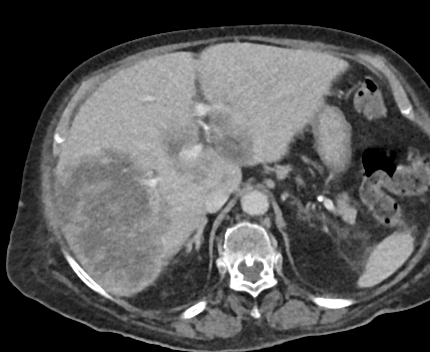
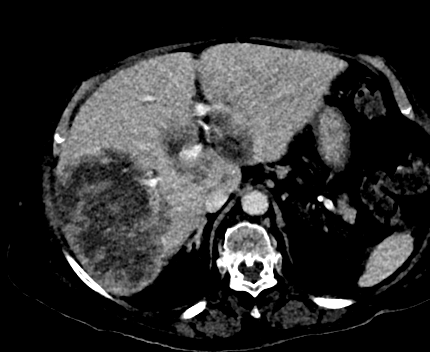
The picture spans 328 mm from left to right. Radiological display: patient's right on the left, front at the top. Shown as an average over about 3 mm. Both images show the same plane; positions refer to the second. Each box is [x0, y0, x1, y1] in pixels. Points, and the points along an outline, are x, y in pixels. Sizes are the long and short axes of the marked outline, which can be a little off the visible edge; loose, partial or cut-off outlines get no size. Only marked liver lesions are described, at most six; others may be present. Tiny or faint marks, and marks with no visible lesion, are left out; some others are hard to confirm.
Portal venous liver CT, axial slice, shown in an abdominal window and a narrow liver window.
{"findings": "This slice shows three marked areas that join into one lesion outside it. (1a) Hypoattenuating part, 109 x 85 mm, in the right liver lobe, outline 106,149 128,154 142,172 141,182 155,198 163,200 168,206 169,223 160,237 162,253 157,261 156,272 149,281 137,288 107,289 94,281 85,259 49,213 56,183 64,169 83,157 97,156. (1b) Hypoattenuating, poorly enhancing part, 44 x 29 mm, in the liver, outline 219,113 227,114 230,117 230,121 233,126 245,130 251,135 253,140 252,156 248,162 238,164 226,160 216,153 214,149 214,141 220,135 221,131 214,124 213,119. (1c) Hypoattenuating part, 49 x 25 mm overall, in the liver, outline 171,124 178,127 189,128 192,134 190,143 180,154 180,157 185,162 192,163 201,157 209,159 210,164 206,169 206,176 202,180 197,182 188,174 178,172 174,168 172,160 166,154 162,144 162,135.", "appearance": "Part 1a's attenuation is about 55 HU; the adjacent liver is about 110 HU. It is partially enhancing, ranging from about 30 to 90 HU."}